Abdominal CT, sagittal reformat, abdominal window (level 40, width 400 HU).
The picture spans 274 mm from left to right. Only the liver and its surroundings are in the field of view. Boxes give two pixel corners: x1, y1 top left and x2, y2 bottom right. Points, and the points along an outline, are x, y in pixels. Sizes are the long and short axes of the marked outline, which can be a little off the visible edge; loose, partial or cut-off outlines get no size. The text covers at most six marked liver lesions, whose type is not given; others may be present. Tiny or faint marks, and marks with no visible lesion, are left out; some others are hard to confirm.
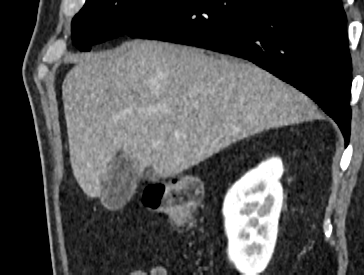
- Findings: Rounded hypoattenuating lesion in the right liver lobe, subcapsular, about 11 x 9 mm.
- Appearance: It is hypoattenuating to the liver parenchyma by about 75 HU (-5 versus 70 HU). It is well circumscribed.
- Position: x1=143 y1=165 x2=154 y2=178.
- Impression: Rounded hypoattenuating lesion in the right liver lobe, up to 1.1 cm here.